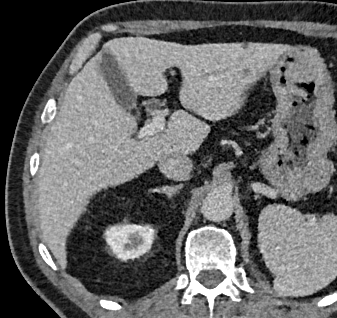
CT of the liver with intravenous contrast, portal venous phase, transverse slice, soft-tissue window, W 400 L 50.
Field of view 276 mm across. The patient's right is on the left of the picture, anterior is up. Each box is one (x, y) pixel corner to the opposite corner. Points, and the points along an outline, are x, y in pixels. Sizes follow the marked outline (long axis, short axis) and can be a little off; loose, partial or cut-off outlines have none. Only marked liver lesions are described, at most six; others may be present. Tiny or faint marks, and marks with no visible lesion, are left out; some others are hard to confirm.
FINDINGS: There is a hypoattenuating focal lesion in the left liver lobe, measuring about 7 mm. At this size it is too small to characterize. Position: (243, 68) to (249, 76).
Impression: Hypoattenuating focal lesion in the left liver lobe, up to 7 mm here.